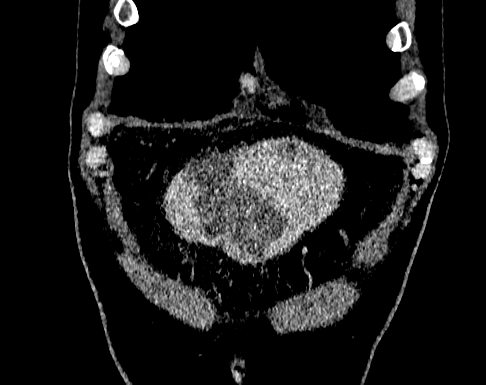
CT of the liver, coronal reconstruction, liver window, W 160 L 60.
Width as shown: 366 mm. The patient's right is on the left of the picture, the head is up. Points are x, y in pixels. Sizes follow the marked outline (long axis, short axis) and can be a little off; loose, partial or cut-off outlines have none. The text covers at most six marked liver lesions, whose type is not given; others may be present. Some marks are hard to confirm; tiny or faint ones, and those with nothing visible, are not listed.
On this image: Two marked liver lesions are seen on this plane. (1) Lobulated hypoattenuating lesion, 88 by 55 mm overall, in the left hepatic lobe, at (242, 215). (2) Hypoattenuating lesion, in the left hepatic lobe, at (286, 151). Lesion 1's attenuation is about 40 HU; the adjacent liver is about 75 HU. Its outline is notched, as when neighboring lesions touch.
Conclusion: Multiple liver lesions in the left lobe, up to 8.8 cm here.